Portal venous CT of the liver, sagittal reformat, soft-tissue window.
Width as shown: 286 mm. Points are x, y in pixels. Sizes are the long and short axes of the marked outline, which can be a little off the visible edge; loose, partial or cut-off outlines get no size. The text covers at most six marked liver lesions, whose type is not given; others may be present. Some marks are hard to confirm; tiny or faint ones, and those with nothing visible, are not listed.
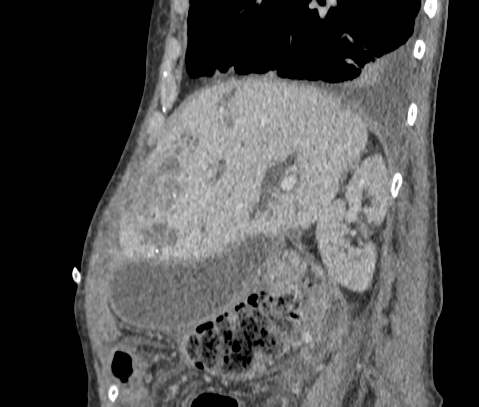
This plane shows a lobulated hypoattenuating lesion in the liver. Its attenuation is about 70 HU; the adjacent liver is about 105 HU. It is partially enhancing, ranging from about 35 to 100 HU. It could be a cluster of lesions or two adjacent lesions that have merged. It lies at (154, 186).